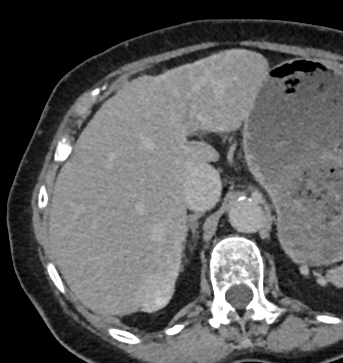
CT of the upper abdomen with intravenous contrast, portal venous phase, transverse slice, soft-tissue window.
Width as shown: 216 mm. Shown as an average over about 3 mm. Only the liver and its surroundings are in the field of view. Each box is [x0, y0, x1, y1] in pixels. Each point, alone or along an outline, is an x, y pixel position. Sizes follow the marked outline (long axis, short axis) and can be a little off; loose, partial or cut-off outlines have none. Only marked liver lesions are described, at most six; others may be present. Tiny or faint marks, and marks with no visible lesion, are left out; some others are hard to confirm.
- Findings: A hyperattenuating lesion is seen in the right lobe, posteriorly.
- Appearance: It measures about 115 HU against about 80 HU in the liver around it. It shows heterogeneous contrast enhancement, from about 95 to 155 HU.
- Position: It lies at (157, 296).
- Impression: Hyperattenuating lesion in the right lobe.